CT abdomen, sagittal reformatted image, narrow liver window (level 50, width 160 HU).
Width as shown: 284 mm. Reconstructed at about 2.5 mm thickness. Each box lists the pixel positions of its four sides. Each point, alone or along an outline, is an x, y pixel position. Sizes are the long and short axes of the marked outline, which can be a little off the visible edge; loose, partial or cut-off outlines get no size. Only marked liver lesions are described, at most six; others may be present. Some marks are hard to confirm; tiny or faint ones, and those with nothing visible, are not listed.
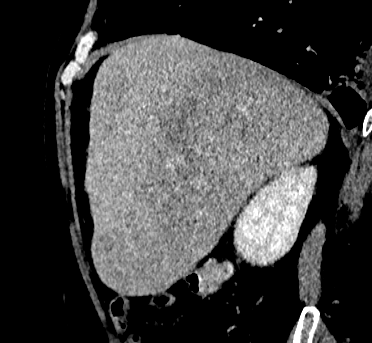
{"findings": "There is an ovoid mildly hypoattenuating lesion in the liver, measuring about 44 by 29 mm.", "appearance": "Its attenuation is about 50 HU; the adjacent liver is about 60 HU.", "position": "Its bounding box is left=161, top=96, right=199, bottom=152.", "impression": "Ovoid mildly hypoattenuating lesion in the liver, 4.4 cm on this plane."}